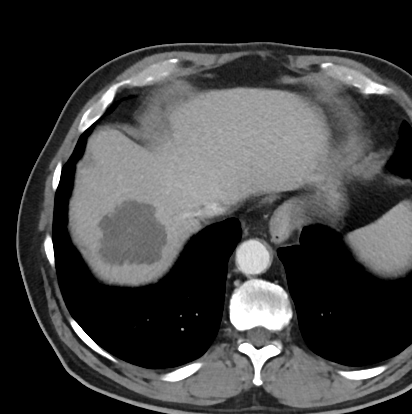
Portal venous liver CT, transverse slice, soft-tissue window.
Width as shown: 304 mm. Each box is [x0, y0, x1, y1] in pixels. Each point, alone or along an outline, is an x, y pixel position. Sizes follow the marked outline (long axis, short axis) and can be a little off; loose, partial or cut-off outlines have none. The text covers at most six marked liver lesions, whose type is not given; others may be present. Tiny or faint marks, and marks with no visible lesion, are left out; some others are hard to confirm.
On this image: A rounded hypoattenuating lesion is seen in the right liver lobe; it measures about 55 by 52 mm on this slice. It measures about 20 HU against about 85 HU in the liver around it. Its margin is well defined. Its outline runs through 128,200 151,205 154,208 154,214 156,218 164,227 166,234 166,243 162,249 161,257 153,263 124,263 117,265 106,263 99,256 98,250 101,231 98,224 100,220 105,215 111,212 117,205.
Impression: Rounded hypoattenuating lesion in the right liver lobe, 5.5 cm on this slice.